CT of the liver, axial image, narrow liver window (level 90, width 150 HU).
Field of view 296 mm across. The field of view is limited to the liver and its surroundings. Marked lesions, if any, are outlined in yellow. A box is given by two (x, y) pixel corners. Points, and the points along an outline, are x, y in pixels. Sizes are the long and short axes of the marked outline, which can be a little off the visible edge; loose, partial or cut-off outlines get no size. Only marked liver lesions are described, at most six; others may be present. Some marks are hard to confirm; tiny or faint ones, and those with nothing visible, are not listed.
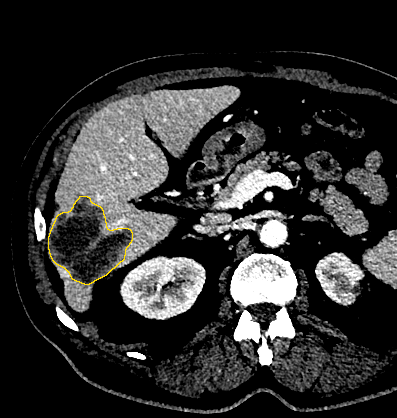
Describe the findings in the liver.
A hypoattenuating mass is seen in the right liver lobe; it measures about 6.5 x 6.2 cm on this slice.
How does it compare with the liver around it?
Its attenuation is about 35 HU; the adjacent liver is about 105 HU. Its attenuation is heterogeneous, from about 15 to 75 HU.